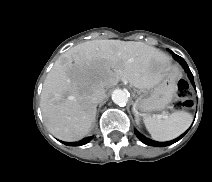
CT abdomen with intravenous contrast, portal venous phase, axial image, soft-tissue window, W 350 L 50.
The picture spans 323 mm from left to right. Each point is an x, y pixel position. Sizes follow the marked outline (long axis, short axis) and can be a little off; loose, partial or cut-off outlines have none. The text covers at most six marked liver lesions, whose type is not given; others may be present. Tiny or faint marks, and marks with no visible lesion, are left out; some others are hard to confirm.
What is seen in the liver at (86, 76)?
Lobulated hypoattenuating lesion in the liver, about 9.3 x 6.6 cm overall. It measures about 85 HU against about 110 HU in the liver around it. Its outline is notched, as when neighboring lesions touch.
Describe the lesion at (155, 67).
Round hypoattenuating mass lesion in the left liver lobe, about 3.1 x 2.6 cm. It measures about 95 HU against about 115 HU in the liver around it.